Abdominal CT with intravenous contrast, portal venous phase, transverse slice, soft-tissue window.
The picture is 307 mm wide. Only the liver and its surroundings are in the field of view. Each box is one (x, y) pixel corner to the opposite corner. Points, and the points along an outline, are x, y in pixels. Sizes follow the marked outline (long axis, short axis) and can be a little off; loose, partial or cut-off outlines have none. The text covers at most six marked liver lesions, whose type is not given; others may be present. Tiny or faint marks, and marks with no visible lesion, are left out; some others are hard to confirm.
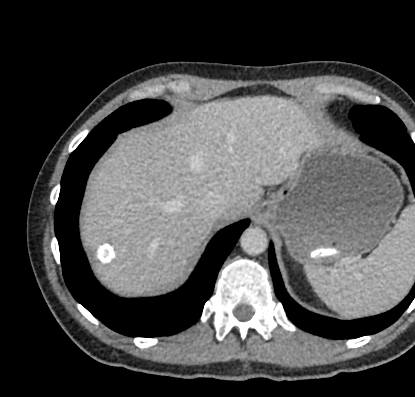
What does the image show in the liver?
There is a markedly hyperattenuating lesion in the right liver lobe, posteriorly, measuring about 14 x 13 mm.
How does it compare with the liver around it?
A markedly hyperattenuating focus of over 300 HU lies within it at (108, 247).
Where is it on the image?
Its bounding box is (96, 245) to (112, 262).